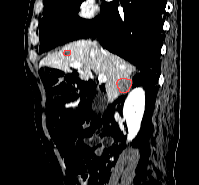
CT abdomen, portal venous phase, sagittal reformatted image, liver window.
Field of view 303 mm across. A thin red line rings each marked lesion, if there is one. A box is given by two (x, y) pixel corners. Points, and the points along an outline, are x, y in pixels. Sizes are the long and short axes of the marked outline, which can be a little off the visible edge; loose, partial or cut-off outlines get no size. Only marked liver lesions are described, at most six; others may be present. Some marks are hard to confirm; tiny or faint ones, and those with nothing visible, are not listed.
Findings: Two focal liver lesions are marked on this plane. (1) 21 by 20 mm hypoattenuating focal lesion in the right liver lobe, at (123, 84). (2) Hypoattenuating lesion, 9 by 7 mm, in the left lobe, at (66, 52). Lesion 1 is hypoattenuating to the liver parenchyma by about 25 HU (80 versus 105 HU).
Conclusion: Two liver lesions in both lobes, the largest 2.1 cm on this plane.